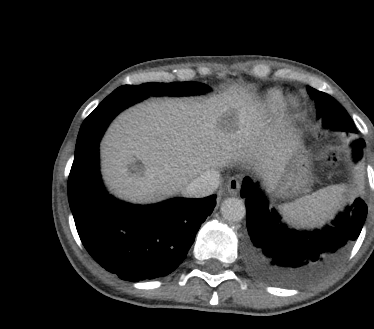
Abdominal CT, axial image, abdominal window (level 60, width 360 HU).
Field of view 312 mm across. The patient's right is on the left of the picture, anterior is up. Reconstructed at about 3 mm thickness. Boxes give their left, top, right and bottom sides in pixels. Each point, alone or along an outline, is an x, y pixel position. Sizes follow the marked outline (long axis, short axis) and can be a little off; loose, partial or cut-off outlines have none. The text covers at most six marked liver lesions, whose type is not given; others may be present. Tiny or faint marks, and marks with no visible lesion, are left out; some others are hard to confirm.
FINDINGS: Two focal liver lesions are marked on this slice. (1) 2.2 x 1.8 cm round hypoattenuating lesion in the left hepatic lobe, within left=217, top=108, right=238, bottom=132. (2) Round hypoattenuating focal lesion, 1.6 x 1.5 cm, in the right hepatic lobe, within left=127, top=159, right=145, bottom=175. Lesion 1 measures about 55 HU against about 95 HU in the liver around it.
Conclusion: Multiple liver lesions in both lobes, up to 2.2 cm here.